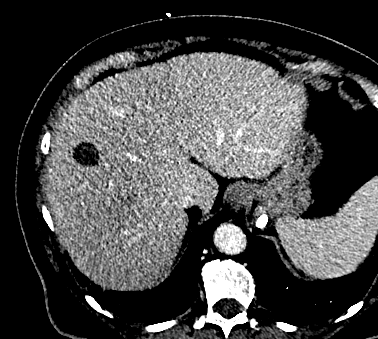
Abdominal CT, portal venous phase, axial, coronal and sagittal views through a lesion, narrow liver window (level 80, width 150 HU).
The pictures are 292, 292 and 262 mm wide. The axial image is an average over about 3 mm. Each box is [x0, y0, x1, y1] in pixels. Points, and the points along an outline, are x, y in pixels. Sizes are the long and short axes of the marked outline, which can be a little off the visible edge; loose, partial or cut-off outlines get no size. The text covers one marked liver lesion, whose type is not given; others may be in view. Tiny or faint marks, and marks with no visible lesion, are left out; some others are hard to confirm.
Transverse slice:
Round hypoattenuating lesion in the right lobe, about 2.0 x 1.8 cm. Its attenuation is about 5 HU; the adjacent liver is about 90 HU. Outline: 81,143 90,143 94,146 98,152 98,158 96,163 84,165 79,163 75,159 74,150.
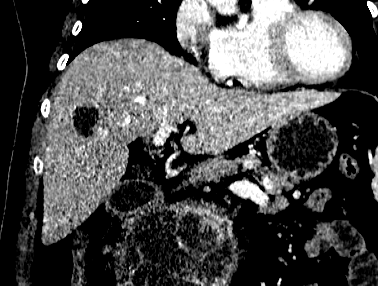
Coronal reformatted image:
2.5 x 1.9 cm. Outline: 85,106 94,107 98,114 98,119 93,125 92,132 87,137 84,137 77,130 74,124 74,115 76,110 79,107.
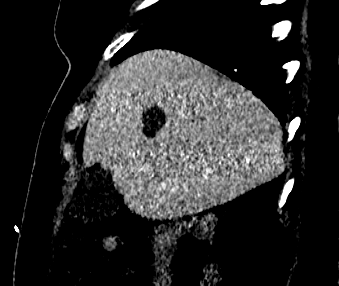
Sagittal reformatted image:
2.6 x 1.8 cm. Its edge follows 153,106 158,107 164,112 165,121 162,126 155,132 153,137 146,137 143,132 143,112 149,107.
Impression: The lesion has a longest axial diameter of 20 mm over all slices, spans 25 mm from top to bottom and holds about 4.2 mL.